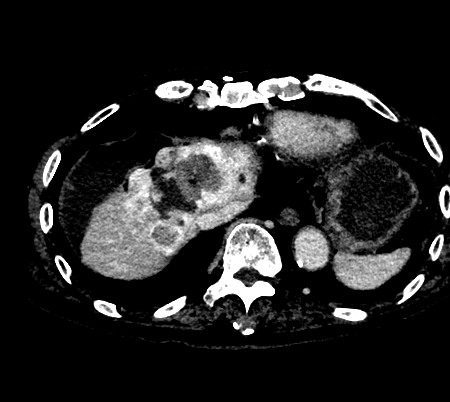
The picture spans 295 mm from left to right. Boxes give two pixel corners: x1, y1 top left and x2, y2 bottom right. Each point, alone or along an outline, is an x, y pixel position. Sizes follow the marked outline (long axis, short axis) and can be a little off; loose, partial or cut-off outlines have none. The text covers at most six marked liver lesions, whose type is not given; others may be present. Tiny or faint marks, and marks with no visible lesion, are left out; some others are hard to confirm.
Liver CT with intravenous contrast, portal venous phase, axial slice, narrow liver window (level 120, width 200 HU).
FINDINGS: This slice shows a large heterogeneously enhancing lesion mostly in the right hepatic lobe. It is partially enhancing, ranging from about 35 to 195 HU. Position: (169, 200).
IMPRESSION: Large heterogeneously enhancing lesion mostly in the right hepatic lobe on this slice.